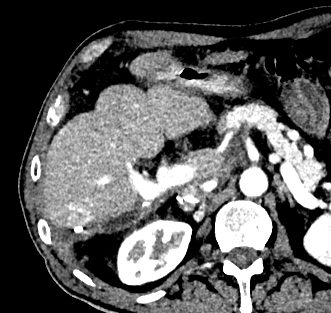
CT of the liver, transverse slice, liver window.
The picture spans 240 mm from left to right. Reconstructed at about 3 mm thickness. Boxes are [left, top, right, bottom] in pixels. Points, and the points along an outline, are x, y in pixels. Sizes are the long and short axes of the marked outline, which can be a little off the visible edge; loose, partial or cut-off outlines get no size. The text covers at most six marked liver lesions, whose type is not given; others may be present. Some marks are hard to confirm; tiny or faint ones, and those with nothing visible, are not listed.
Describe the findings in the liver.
This slice shows a hyperattenuating lesion in the right liver lobe, toward the back.
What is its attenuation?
It measures about 110 HU against about 85 HU in the liver around it.
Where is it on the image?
Location on the image: (83, 217).